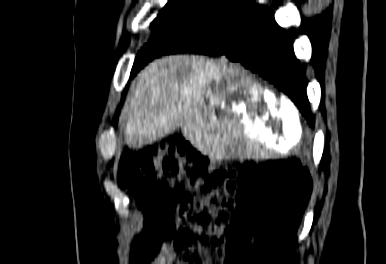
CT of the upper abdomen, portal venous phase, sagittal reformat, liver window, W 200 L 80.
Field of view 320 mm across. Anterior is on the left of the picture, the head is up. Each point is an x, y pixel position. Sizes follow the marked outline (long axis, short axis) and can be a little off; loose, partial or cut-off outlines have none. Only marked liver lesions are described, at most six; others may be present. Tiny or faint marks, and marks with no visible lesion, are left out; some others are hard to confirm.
On this image: Two marked liver lesions are seen on this plane. (1) Large heterogeneous lesion in the right lobe, subcapsular, at (237, 96). (2) 19 x 15 mm hypoattenuating lesion in the right hepatic lobe, at (238, 148). Lesion 1 could be a cluster of lesions or two adjacent lesions that have merged. A markedly hyperattenuating focus of over 300 HU lies within it.
Impression: Two liver lesions in the right lobe on this plane.